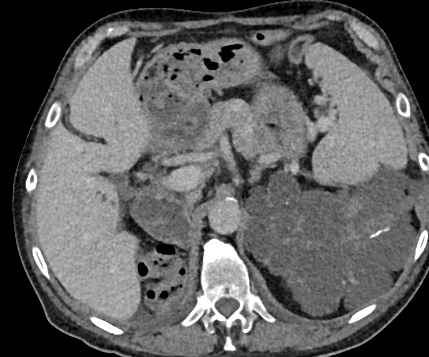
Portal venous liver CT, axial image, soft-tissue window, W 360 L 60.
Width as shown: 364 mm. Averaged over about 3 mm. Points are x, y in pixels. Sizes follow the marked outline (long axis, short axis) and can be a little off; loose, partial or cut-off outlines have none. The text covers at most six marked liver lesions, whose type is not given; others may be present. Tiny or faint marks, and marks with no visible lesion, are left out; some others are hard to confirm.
At least two marked liver lesions are seen on this slice. (1) Hypoattenuating lesion, 0.6 cm, in the right lobe, at (104, 197). (2) 0.5 cm hypoattenuating focal lesion in the right hepatic lobe, at (113, 203). At this size, both are too small to characterize.